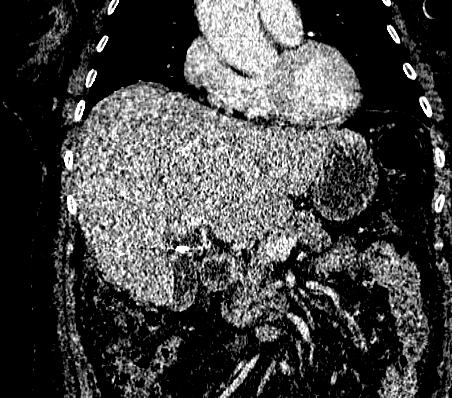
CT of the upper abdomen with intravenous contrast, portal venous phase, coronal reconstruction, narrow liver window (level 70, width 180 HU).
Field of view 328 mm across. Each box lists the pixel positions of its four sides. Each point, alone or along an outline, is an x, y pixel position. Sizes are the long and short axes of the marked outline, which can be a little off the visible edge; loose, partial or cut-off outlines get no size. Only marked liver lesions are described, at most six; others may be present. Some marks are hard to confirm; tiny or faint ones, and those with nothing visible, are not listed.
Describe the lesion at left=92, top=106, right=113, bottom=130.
Oval hypoattenuating focal lesion in the right lobe, about 19 by 14 mm. It measures about 60 HU against about 90 HU in the liver around it.
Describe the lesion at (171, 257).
Poorly enhancing, hypoattenuating lesion in the liver. It is hypoattenuating to the liver parenchyma by about 40 HU (50 versus 90 HU). Its outline is notched, as when neighboring lesions touch.